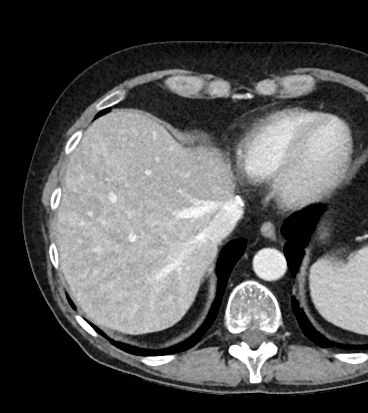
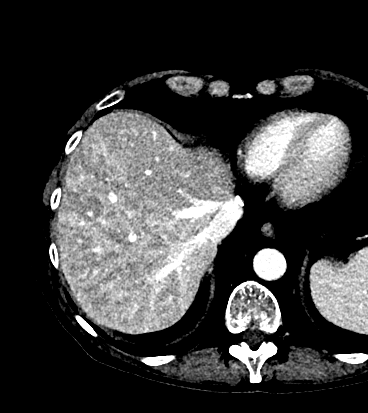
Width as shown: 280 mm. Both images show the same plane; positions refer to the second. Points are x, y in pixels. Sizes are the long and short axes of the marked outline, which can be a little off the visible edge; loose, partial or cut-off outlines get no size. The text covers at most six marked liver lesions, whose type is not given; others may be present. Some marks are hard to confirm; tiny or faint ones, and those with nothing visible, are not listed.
CT of the upper abdomen with intravenous contrast, portal venous phase, axial image, shown in an abdominal window and a narrow liver window.
{"findings": "Hypoattenuating lesion in the right lobe.", "appearance": "It measures about 105 HU against about 125 HU in the liver around it.", "position": "It lies at (89, 207).", "impression": "Hypoattenuating lesion in the right lobe on this slice."}